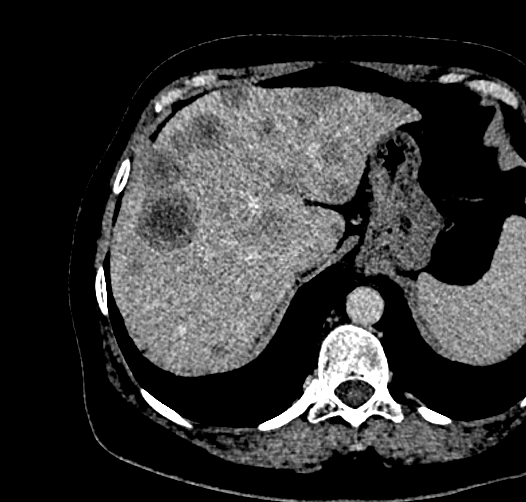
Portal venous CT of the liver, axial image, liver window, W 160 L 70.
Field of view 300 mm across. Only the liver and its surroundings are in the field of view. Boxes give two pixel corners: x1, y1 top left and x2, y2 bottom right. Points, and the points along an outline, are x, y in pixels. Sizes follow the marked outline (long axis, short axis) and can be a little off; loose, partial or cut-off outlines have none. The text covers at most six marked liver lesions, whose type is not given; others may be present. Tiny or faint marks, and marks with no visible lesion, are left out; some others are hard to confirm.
There are at least nine marked areas on this slice; they are parts of at least seven liver lesions. (1a) Hypoattenuating part mainly in the right lobe, 8.4 x 3.5 cm overall, outline 202,113 221,121 225,139 213,148 196,148 184,159 187,174 178,187 195,204 195,233 188,243 176,249 151,247 135,229 147,192 138,166 150,151 168,148 171,137 183,130 193,116. (2) Hypoattenuating lesion in the liver, at (289, 180). This slice passes near its lower end. (3a) Lobulated faintly hypoattenuating part, 2.9 x 1.3 cm overall, in the left hepatic lobe, outline 320,91 337,91 339,98 330,107 307,114 305,122 299,123 297,120 298,117 305,113 300,104 300,99 307,94. (4) 1.9 x 1.8 cm round hypoattenuating lesion in the liver, within x1=256 y1=207 x2=287 y2=236. (5) Round hypoattenuating lesion, 1.6 x 1.4 cm, in the liver, within x1=221 y1=85 x2=247 y2=109. (6) Ovoid hypoattenuating focal lesion, in the left hepatic lobe, abutting the liver capsule, at (333, 189). It is larger on the slices above. Part 1a measures about 50 HU against about 80 HU in the liver around it. It could be a cluster of lesions or two adjacent lesions that have merged.